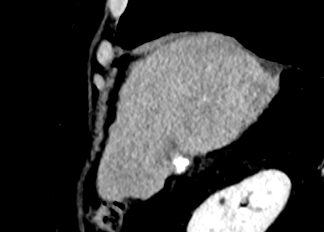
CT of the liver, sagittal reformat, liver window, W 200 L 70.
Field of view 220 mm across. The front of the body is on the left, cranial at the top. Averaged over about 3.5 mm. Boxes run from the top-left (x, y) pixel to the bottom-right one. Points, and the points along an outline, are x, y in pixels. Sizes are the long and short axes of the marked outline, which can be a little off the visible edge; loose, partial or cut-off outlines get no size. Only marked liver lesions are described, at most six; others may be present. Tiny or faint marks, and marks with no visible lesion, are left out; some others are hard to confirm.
Hyperattenuating focal lesion in the right hepatic lobe, subcapsular. It is hyperattenuating to the liver parenchyma by about 35 HU (130 versus 95 HU). A markedly hyperattenuating focus of over 300 HU lies within it at (179, 163). Location on the image: (179, 161).